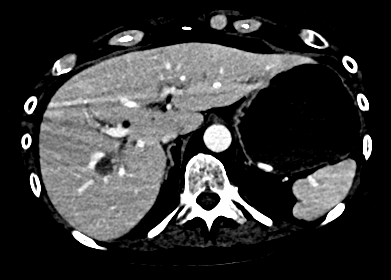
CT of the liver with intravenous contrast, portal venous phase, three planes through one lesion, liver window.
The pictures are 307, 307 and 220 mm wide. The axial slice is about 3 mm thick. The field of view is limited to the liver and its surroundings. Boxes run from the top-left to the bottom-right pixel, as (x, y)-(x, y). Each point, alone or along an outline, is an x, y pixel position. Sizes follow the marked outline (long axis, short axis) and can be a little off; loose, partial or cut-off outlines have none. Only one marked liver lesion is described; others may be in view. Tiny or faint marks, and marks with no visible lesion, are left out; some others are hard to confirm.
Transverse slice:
A round poorly enhancing, hypoattenuating lesion is seen in the right hepatic lobe; it measures about 16 by 14 mm on this slice. It is hypoattenuating to the liver parenchyma by about 60 HU (60 versus 120 HU). It is well circumscribed. It lies within (95, 156)-(114, 174).
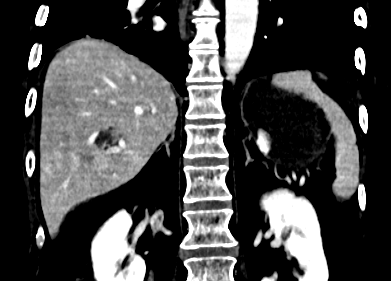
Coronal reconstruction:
Position: (105, 137).
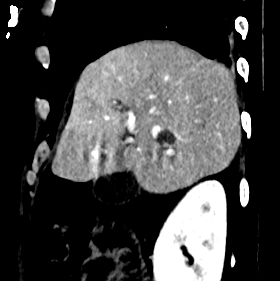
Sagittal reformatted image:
15 by 12 mm. Its bounding box is (157, 130)-(174, 144).
Impression: Round poorly enhancing, hypoattenuating lesion in the right hepatic lobe.